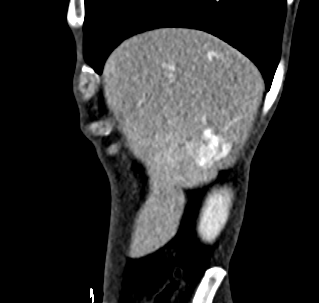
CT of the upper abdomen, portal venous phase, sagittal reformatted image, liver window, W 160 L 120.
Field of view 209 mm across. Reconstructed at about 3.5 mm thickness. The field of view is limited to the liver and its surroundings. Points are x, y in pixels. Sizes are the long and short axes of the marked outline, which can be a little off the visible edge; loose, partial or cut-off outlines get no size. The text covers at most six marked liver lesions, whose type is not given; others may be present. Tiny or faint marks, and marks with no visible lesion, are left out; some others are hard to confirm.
- Findings: Lobulated hyperattenuating lesion in the right lobe.
- Appearance: It is hyperattenuating to the liver parenchyma by about 40 HU (170 versus 130 HU). It enhances unevenly, from about 140 to 205 HU. It may consist of adjoining lesions.
- Position: (209, 148).
- Impression: Lobulated hyperattenuating lesion in the right lobe on this plane.